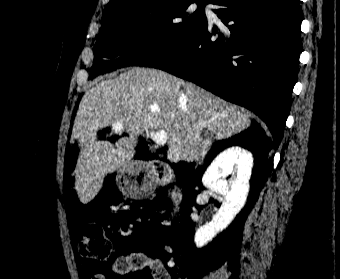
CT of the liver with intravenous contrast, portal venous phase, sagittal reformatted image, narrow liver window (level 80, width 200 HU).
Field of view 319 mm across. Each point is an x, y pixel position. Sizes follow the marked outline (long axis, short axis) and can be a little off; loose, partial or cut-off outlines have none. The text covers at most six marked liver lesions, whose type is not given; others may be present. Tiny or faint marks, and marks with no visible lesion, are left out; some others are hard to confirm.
Findings: This plane shows two marked liver lesions. (1) Hypoattenuating, poorly enhancing focal lesion, 1.5 x 1.1 cm, in the right hepatic lobe, at (207, 135). (2) 0.7 cm hypoattenuating lesion in the liver, at (182, 88). Lesion 1 measures about 50 HU against about 95 HU in the liver around it.
Impression: Two liver lesions, the largest 1.5 cm on this plane.